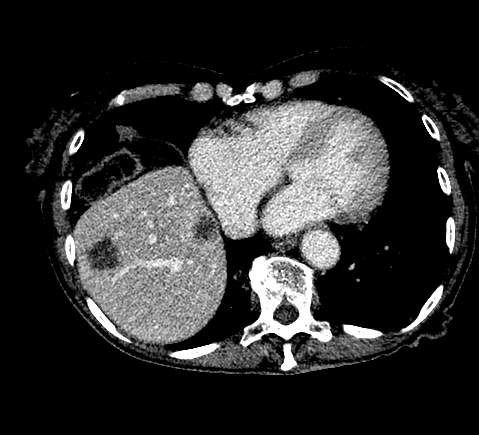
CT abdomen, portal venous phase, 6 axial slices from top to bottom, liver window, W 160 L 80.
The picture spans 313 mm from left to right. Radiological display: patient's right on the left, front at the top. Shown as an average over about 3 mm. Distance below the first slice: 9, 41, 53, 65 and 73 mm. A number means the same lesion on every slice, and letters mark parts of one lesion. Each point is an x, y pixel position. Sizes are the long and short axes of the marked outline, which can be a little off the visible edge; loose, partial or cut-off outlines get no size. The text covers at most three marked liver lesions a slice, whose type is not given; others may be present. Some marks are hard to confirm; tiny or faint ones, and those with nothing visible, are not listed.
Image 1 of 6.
Two marked liver lesions are seen on this slice. (1) Round hypoattenuating lesion, 2.4 x 2.3 cm, in the right lobe, at (102, 255). (2) Round hypoattenuating, poorly enhancing focal lesion, 1.8 x 1.6 cm, in the right lobe, at (206, 228). Lesion 1 is hypoattenuating to the liver parenchyma by about 60 HU (35 versus 95 HU). It is well circumscribed.
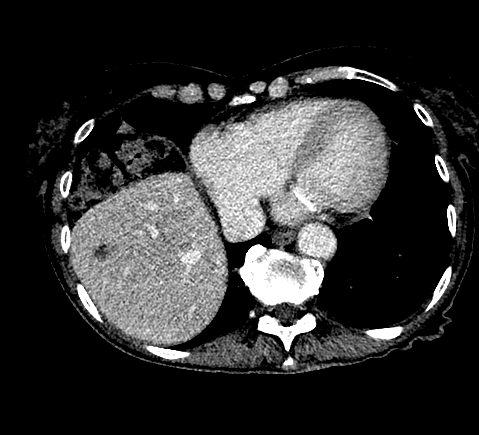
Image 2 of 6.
(1) There is a poorly enhancing, hypoattenuating focal lesion in the right liver lobe. It is larger on the slices above. Its attenuation is about 45 HU; the adjacent liver is about 95 HU. Location on the image: (103, 251).
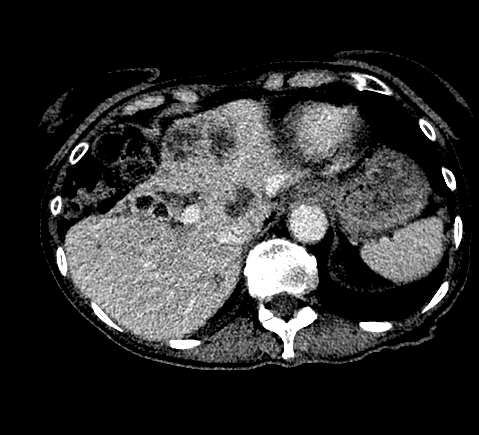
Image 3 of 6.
Three focal liver lesions are marked on this slice. (3) Hypoattenuating lesion, in the liver, at (186, 142). (4) Oval hypoattenuating, poorly enhancing focal lesion, 2.4 x 1.8 cm, in the liver, at (239, 201). (5) Round hypoattenuating lesion, in the right lobe, toward the back, at (216, 279). This slice passes near its upper end. Lesion 3 is hypoattenuating to the liver parenchyma by about 35 HU (60 versus 95 HU). It is partially enhancing, ranging from about 25 to 95 HU.
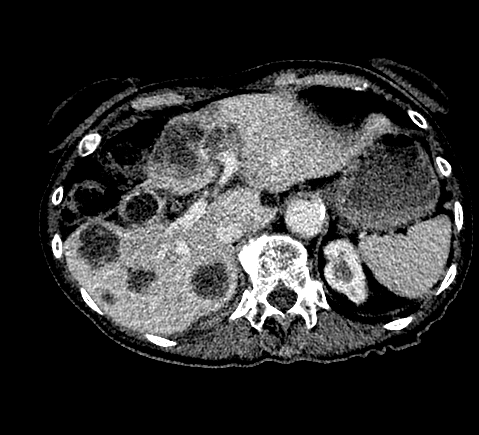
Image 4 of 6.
Six marked liver lesions are seen on this slice. (3) Large hypoattenuating lesion, in the liver, at (186, 147). (6) 3.0 x 2.7 cm rounded hypoattenuating mass in the right hepatic lobe, at (99, 245). (5) 2.7 x 2.6 cm hypoattenuating lesion mostly in the right hepatic lobe, at (210, 281). Lesion 3 is hypoattenuating to the liver parenchyma by about 45 HU (55 versus 100 HU). It is partially enhancing, ranging from about 25 to 100 HU.
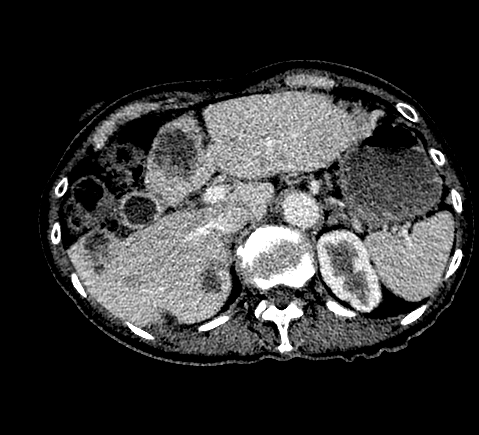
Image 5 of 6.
Three focal liver lesions are marked on this slice. (3) Poorly enhancing, hypoattenuating mass lesion, 3.7 x 3.2 cm, mainly in the right lobe, at (176, 151). (6) Poorly enhancing, hypoattenuating lesion in the right lobe, 2.7 x 1.7 cm overall, at (96, 244). (5) 1.8 x 1.5 cm hypoattenuating, poorly enhancing focal lesion in the right liver lobe, toward the back, at (210, 281). Lesion 3 is hypoattenuating to the liver parenchyma by about 50 HU (50 versus 100 HU).
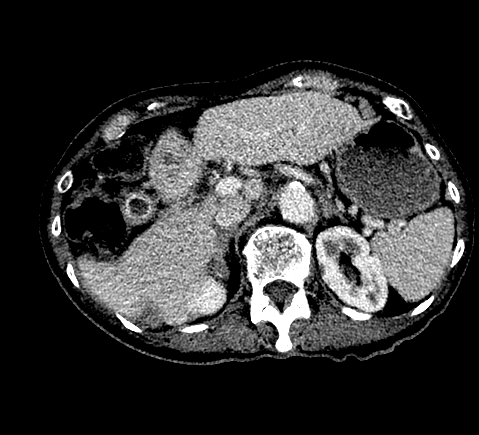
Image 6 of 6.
(3) This slice shows a hypoattenuating focal lesion in the right liver lobe, anteriorly. It is larger on the slices above. It is hypoattenuating to the liver parenchyma by about 20 HU (75 versus 95 HU). Position: (174, 160).
Impression: Nine marked liver lesions are seen on these slices.